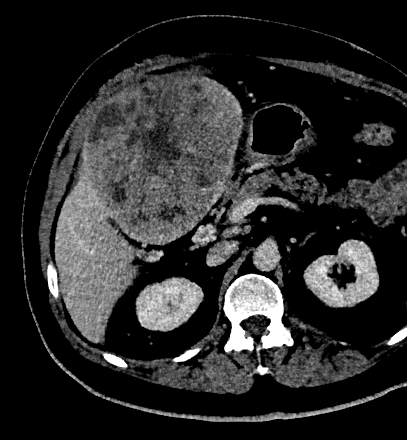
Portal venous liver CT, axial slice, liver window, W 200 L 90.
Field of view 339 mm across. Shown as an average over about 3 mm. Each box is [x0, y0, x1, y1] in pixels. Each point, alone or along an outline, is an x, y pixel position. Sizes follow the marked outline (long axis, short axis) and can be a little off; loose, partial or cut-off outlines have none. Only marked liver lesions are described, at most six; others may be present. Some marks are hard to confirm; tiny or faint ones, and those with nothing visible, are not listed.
Findings: There is a hypoattenuating lesion in the liver, subcapsular, measuring about 147 by 125 mm. It measures about 60 HU against about 100 HU in the liver around it. It enhances only in part, measuring from about 25 to 90 HU. Its bounding box is [86, 76, 243, 241].
Impression: Hypoattenuating lesion in the liver, up to 14.7 cm here.